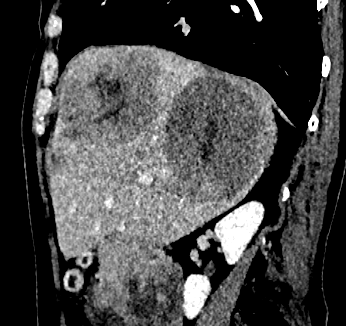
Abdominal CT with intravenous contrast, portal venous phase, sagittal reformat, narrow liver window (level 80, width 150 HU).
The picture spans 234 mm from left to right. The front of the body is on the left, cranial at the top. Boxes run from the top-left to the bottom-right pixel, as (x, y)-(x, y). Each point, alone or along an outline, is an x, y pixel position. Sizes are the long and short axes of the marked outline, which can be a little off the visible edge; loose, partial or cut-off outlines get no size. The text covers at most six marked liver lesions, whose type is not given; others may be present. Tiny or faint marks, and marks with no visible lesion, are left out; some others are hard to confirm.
There are at least three marked areas on this plane; they are parts of at least two liver lesions. (1a) Hypoattenuating part, 8.5 x 6.6 cm, in the liver, outline (204, 77) (218, 78) (232, 89) (249, 97) (263, 122) (263, 129) (256, 148) (258, 170) (255, 178) (235, 195) (222, 201) (201, 201) (188, 197) (179, 189) (179, 181) (168, 158) (167, 127) (176, 99) (185, 87) (193, 81). (1b) Large hypoattenuating part, in the liver, at (116, 105). (2) Hypoattenuating focal lesion in the left hepatic lobe, at (56, 160). Part 1a is hypoattenuating to the liver parenchyma by about 30 HU (60 versus 90 HU).